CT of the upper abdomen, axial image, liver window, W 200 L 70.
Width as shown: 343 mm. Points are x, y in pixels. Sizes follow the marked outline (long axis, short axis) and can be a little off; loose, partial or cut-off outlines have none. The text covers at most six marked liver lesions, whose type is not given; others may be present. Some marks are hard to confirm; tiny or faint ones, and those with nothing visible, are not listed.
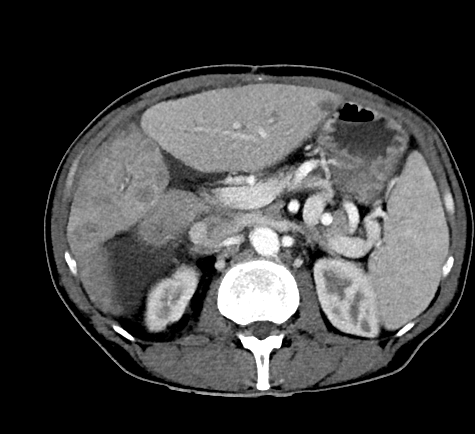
This slice shows at least three marked liver lesions. (1) Oval mildly hypoattenuating lesion in the right lobe, at (88, 230). It is larger on the slices above. (2) 13 x 12 mm slightly hypoattenuating lesion in the right lobe, at (145, 194). (3) Hypoattenuating lesion, 11 x 9 mm, in the left hepatic lobe, at (326, 106). Lesion 1's attenuation is about 70 HU; the adjacent liver is about 80 HU.